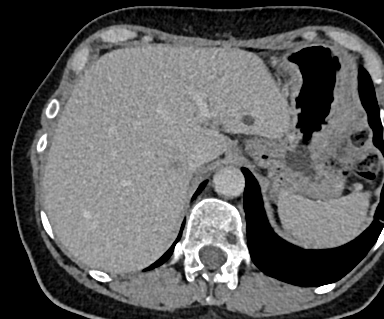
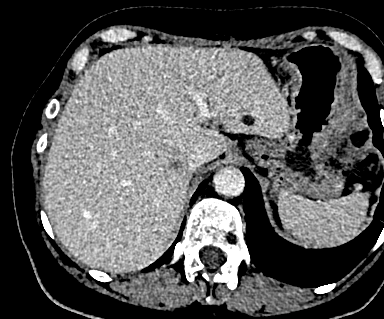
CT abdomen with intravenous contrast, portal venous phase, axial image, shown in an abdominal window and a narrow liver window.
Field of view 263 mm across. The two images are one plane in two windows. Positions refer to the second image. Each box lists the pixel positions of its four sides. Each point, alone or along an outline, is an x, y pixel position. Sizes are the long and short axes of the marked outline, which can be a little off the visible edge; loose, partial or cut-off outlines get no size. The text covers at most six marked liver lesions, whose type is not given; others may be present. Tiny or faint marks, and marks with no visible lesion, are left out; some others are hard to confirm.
On this image: Two focal liver lesions are marked on this slice. (1) 9 x 7 mm hypoattenuating lesion in the left hepatic lobe, outline (245, 115) (250, 115) (254, 119) (253, 124) (248, 125) (242, 121) (242, 117). (2) Hypoattenuating lesion in the liver, at (176, 165). This slice passes near its upper end. Lesion 1 is too small to characterize.
IMPRESSION: Multiple liver lesions, up to 9 mm here.